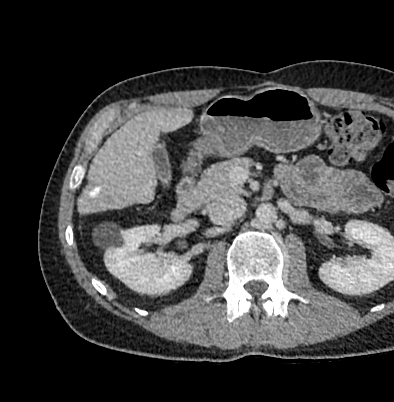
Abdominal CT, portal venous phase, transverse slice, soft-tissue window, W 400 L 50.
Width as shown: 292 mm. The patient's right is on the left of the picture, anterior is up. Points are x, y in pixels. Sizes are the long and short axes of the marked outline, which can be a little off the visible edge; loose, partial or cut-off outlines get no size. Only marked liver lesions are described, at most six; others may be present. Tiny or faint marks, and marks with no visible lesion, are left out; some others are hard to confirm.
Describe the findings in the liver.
This slice shows a hyperattenuating lesion in the right hepatic lobe. This slice passes near its lower end.
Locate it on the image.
Location on the image: (95, 191).